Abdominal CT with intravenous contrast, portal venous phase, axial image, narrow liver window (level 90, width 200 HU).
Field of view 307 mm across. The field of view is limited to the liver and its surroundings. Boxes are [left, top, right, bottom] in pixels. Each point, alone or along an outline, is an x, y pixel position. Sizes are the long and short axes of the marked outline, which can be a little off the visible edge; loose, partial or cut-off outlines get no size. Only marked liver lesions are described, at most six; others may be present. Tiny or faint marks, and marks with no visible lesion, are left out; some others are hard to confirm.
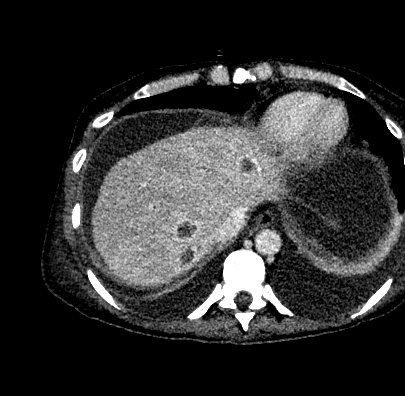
- Findings: Three marked liver lesions are seen on this slice. (1) 1.3 x 1.1 cm poorly enhancing, hypoattenuating lesion in the right hepatic lobe, outline 184,223 187,223 194,227 192,234 189,236 181,236 178,233 178,227. (2) Poorly enhancing, hypoattenuating lesion, 1.1 x 1.1 cm, in the left liver lobe, outline 246,158 249,158 254,164 254,168 252,170 242,170 241,162. (3) Hypoattenuating, poorly enhancing lesion, 1.1 x 0.8 cm, in the right hepatic lobe, posteriorly, outline 186,250 190,250 193,253 191,260 188,262 184,262 181,259 181,255.
- Appearance: Lesion 1 is hypoattenuating to the liver parenchyma by about 65 HU (50 versus 115 HU). It is well circumscribed.
- Impression: Multiple liver lesions in both lobes, up to 1.3 cm here. All are hypoattenuating to the liver.